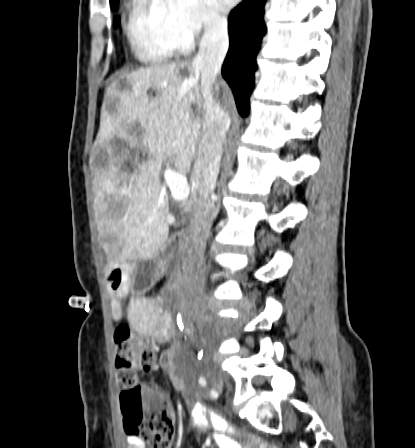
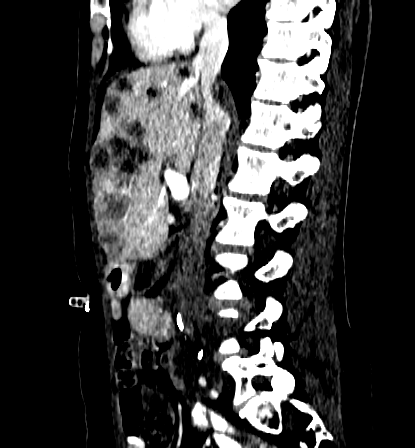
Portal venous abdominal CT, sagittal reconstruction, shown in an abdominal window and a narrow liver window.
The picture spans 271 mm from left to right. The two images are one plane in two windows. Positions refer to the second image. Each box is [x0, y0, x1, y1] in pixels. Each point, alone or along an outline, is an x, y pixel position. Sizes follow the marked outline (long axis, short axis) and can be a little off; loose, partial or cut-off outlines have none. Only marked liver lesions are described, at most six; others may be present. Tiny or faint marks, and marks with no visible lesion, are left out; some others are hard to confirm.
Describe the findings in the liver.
There are five marked areas on this plane; they are parts of four liver lesions. (1) Large hypoattenuating lesion, mostly in the left hepatic lobe, at (119, 158). (2) Round poorly enhancing, hypoattenuating focal lesion, 1.1 x 1.0 cm, in the left hepatic lobe, within [117, 76, 130, 93]. (3a) Hypoattenuating part in the liver, at (197, 112). Only its margin lies in this plane. (3b) Rounded poorly enhancing, hypoattenuating part in the liver, at (184, 71). This plane passes near its edge. (4) Hypoattenuating lesion, 0.9 cm, in the liver, within [147, 87, 160, 98].
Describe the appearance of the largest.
Lesion 1 is hypoattenuating to the liver parenchyma by about 50 HU (90 versus 140 HU). It enhances unevenly, from about 40 to 140 HU. It may consist of adjoining lesions.